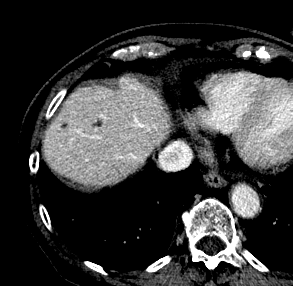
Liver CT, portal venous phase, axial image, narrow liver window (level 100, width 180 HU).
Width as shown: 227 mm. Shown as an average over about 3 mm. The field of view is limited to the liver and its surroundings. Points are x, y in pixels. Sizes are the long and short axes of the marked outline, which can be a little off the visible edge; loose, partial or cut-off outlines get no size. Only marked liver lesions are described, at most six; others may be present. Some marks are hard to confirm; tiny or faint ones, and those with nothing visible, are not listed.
FINDINGS: Two marked liver lesions are seen on this slice. (1) 0.6 cm hypoattenuating focal lesion in the right hepatic lobe, at (98, 123). (2) Hypoattenuating lesion, 0.5 cm, in the right hepatic lobe, at (64, 125). Both are too small to characterize.
Conclusion: Multiple liver lesions in the right lobe, up to 6 mm here.